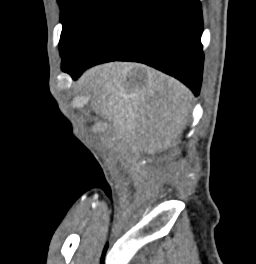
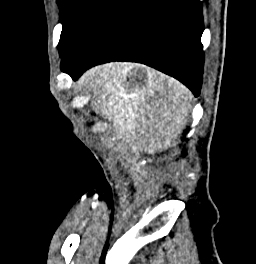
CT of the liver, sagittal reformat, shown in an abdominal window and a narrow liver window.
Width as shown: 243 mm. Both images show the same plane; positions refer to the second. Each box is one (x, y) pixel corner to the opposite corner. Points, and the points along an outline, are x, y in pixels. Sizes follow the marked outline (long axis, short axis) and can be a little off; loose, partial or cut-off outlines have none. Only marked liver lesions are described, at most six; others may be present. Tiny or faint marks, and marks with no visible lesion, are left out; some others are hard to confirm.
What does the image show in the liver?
There is a hypoattenuating lesion in the right hepatic lobe, measuring about 27 by 22 mm.
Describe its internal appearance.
It is hypoattenuating to the liver parenchyma by about 40 HU (55 versus 95 HU).
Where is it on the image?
Its outline runs through 132,68 142,68 146,73 148,78 147,84 145,86 143,86 141,89 128,93 122,86 122,82 126,74.